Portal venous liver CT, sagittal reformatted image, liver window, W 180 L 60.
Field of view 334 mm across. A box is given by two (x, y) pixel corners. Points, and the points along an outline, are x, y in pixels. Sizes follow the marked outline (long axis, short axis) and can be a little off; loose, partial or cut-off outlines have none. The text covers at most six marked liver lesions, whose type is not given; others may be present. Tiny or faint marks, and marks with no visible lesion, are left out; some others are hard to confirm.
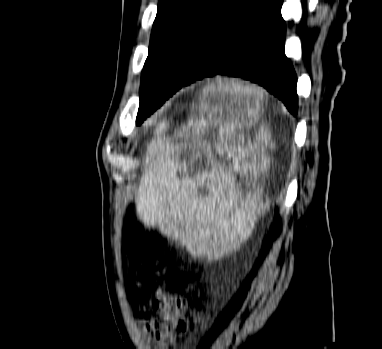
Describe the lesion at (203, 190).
Hypoattenuating, poorly enhancing lesion in the right liver lobe. It is hypoattenuating to the liver parenchyma by about 40 HU (45 versus 85 HU).
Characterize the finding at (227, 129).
Large hypoattenuating lesion in the right liver lobe. It measures about 55 HU against about 75 HU in the liver around it. It enhances only in part, measuring from about 25 to 80 HU. Its outline is notched, as when neighboring lesions touch.